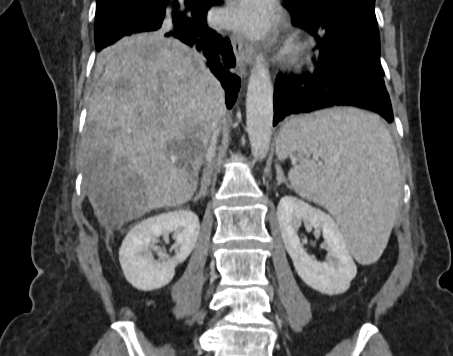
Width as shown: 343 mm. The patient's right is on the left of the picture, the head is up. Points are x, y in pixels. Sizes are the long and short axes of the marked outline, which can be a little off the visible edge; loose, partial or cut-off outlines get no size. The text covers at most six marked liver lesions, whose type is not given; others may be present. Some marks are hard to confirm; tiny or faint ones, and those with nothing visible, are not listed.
CT of the upper abdomen, portal venous phase, coronal reconstruction, soft-tissue window.
{"findings": "There are at least seven marked areas on this plane; they are parts of at least two liver lesions. (1a) 6.4 x 4.5 cm hypoattenuating, poorly enhancing part in the right lobe, subcapsular, at (117, 194). (1b) Hypoattenuating, poorly enhancing part, 2.9 x 2.7 cm, in the liver, at (190, 149). (1c) Hypoattenuating part, in the right lobe, at (149, 51). (1d) 2.0 x 1.4 cm hypoattenuating part in the right liver lobe, at (121, 85). (1e) Hypoattenuating part in the right hepatic lobe, at (162, 86). (1f) Hypoattenuating part, in the right hepatic lobe, at (90, 127).", "appearance": "Part 1a measures about 40 HU against about 80 HU in the liver around it.", "impression": "Multiple liver lesions. All are hypoattenuating to the liver."}